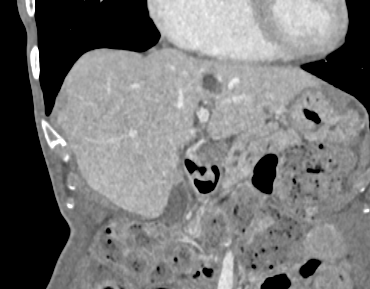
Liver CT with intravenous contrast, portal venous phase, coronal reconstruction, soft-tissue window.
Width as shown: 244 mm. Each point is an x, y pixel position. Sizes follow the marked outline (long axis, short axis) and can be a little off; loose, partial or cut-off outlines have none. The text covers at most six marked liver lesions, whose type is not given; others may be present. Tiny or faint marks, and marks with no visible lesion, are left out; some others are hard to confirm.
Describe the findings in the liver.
There is an oval hypoattenuating lesion in the left lobe, measuring about 16 x 11 mm.
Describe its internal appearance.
It measures about 30 HU against about 125 HU in the liver around it. Its margin is well defined.